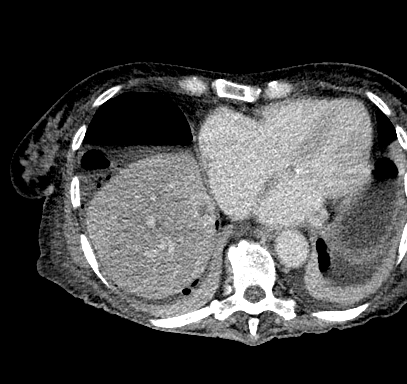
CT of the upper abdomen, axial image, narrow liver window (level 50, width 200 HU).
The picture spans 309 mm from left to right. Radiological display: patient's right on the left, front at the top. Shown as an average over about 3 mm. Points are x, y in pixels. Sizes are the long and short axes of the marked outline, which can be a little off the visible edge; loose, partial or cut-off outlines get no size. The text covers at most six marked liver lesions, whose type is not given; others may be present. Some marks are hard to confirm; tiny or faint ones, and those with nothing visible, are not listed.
FINDINGS: This slice shows a rounded hypoattenuating lesion in the liver, about 11 by 10 mm. It is hypoattenuating to the liver parenchyma by about 25 HU (50 versus 75 HU). It lies at (204, 209).
Conclusion: Rounded hypoattenuating lesion in the liver, 1.1 cm on this slice.